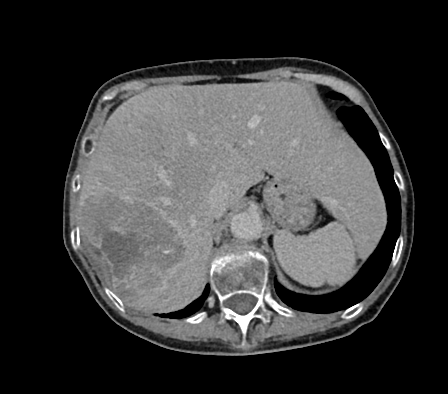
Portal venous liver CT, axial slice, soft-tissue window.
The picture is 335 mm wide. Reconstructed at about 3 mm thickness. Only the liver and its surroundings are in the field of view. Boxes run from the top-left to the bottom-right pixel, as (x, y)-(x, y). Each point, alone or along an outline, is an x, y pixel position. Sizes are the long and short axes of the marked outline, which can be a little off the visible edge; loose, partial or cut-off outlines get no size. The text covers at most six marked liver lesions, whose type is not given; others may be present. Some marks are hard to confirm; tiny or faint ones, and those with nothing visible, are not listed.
Hypoattenuating mass in the right hepatic lobe, about 92 x 61 mm. It is hypoattenuating to the liver parenchyma by about 25 HU (60 versus 85 HU). It is partially enhancing, ranging from about 25 to 85 HU. Location on the image: (83, 193)-(184, 303).